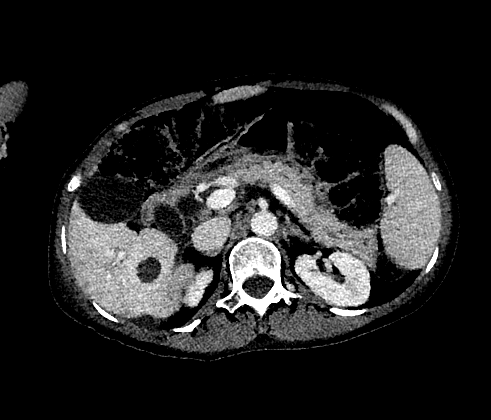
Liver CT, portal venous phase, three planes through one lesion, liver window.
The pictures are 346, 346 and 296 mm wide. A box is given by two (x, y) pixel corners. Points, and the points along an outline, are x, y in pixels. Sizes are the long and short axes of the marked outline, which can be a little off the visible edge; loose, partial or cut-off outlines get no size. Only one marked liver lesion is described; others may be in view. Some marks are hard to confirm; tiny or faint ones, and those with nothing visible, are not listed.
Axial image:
Rounded hypoattenuating lesion in the right hepatic lobe, toward the back, about 1.9 x 1.7 cm. It measures about 30 HU against about 110 HU in the liver around it. It is well defined. Location on the image: (137, 257)-(160, 282).
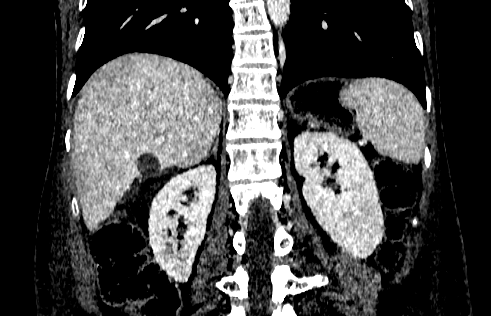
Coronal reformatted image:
1.8 x 1.6 cm. Position: (137, 153)-(160, 175).
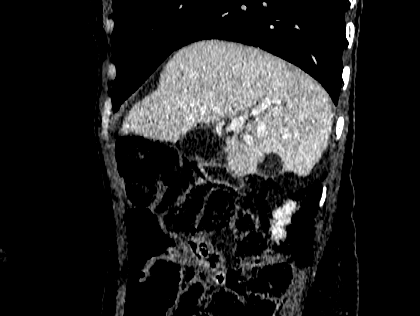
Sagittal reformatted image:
1.9 x 1.6 cm. Location on the image: (257, 153)-(282, 175).
IMPRESSION: The lesion has a longest axial diameter of 19 mm over all slices, spans 16 mm from top to bottom and holds about 2.6 mL.